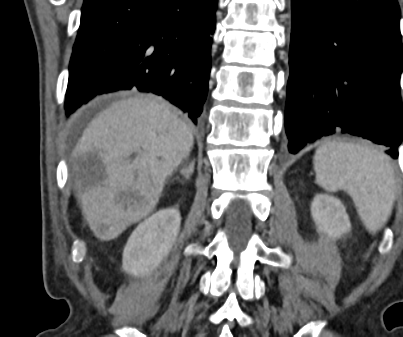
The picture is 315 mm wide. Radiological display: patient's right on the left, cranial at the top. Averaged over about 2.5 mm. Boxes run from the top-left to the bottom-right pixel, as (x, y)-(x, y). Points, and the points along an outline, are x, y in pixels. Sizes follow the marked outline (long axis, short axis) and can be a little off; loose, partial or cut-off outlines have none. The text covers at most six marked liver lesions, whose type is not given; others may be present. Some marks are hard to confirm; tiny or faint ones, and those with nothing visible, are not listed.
CT of the upper abdomen, portal venous phase, coronal reformatted image, abdominal window (level 60, width 360 HU).
{"findings": "There are three marked areas on this plane; they are parts of two liver lesions. (1a) Poorly enhancing, hypoattenuating part in the right lobe, at (89, 170). This plane passes near its edge. (1b) Oval poorly enhancing, hypoattenuating part in the right liver lobe, at (132, 197). This plane passes near its edge. (2) Hypoattenuating lesion, 8 by 6 mm, in the right liver lobe, within (97, 223)-(107, 232). At this size, lesion 2 is too small to characterize.", "appearance": "Part 1a measures about 35 HU against about 85 HU in the liver around it.", "impression": "Multiple liver lesions in the right lobe. All are hypoattenuating to the liver."}